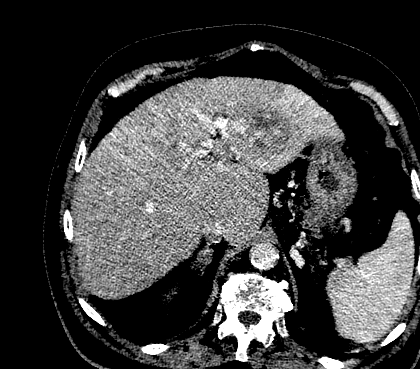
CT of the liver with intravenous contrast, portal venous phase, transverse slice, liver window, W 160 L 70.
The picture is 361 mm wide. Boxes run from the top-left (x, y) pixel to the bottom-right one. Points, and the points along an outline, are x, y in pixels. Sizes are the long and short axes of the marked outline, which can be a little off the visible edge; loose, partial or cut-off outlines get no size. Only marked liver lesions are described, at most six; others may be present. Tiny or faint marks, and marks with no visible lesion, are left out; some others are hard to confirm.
On this image: This slice shows a hypoattenuating mass in the left liver lobe. It measures about 70 HU against about 90 HU in the liver around it. It lies at (258, 129).
Summary: Hypoattenuating mass in the left liver lobe.